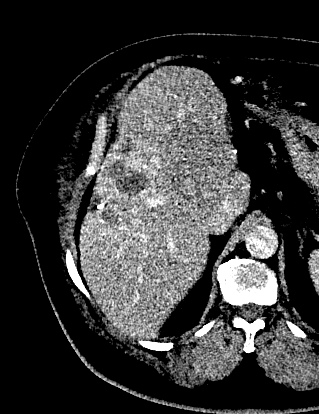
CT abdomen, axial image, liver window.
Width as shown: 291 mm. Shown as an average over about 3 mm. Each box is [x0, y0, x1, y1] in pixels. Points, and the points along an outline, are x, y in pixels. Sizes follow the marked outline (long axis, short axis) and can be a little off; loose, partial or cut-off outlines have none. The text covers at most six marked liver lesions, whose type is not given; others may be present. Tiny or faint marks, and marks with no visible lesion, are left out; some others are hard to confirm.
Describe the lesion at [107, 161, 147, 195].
Hypoattenuating mass in the right liver lobe, about 3.8 x 2.3 cm. Its attenuation is about 40 HU; the adjacent liver is about 85 HU.
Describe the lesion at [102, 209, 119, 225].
Hypoattenuating lesion in the right liver lobe, about 1.9 x 1.3 cm. It is hypoattenuating to the liver parenchyma by about 25 HU (55 versus 80 HU).
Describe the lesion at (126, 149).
Hypoattenuating focal lesion in the right hepatic lobe.